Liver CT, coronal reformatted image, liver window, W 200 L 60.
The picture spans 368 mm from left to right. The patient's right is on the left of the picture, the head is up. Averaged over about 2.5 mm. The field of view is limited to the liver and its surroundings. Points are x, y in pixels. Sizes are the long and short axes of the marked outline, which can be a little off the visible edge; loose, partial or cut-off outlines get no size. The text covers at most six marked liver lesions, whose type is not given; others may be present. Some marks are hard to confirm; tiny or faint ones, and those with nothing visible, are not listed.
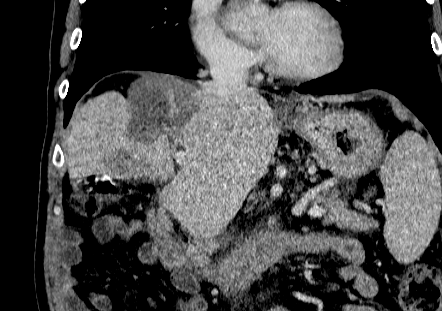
On this image: This plane shows at least two marked areas that join into one lesion outside it. (1a) Hypoattenuating part, 69 by 56 mm, mostly in the right hepatic lobe, subcapsular, at (161, 105). (1b) Hypoattenuating part, 38 by 23 mm, in the right liver lobe, at (122, 162). Part 1a's attenuation is about 40 HU; the adjacent liver is about 80 HU.